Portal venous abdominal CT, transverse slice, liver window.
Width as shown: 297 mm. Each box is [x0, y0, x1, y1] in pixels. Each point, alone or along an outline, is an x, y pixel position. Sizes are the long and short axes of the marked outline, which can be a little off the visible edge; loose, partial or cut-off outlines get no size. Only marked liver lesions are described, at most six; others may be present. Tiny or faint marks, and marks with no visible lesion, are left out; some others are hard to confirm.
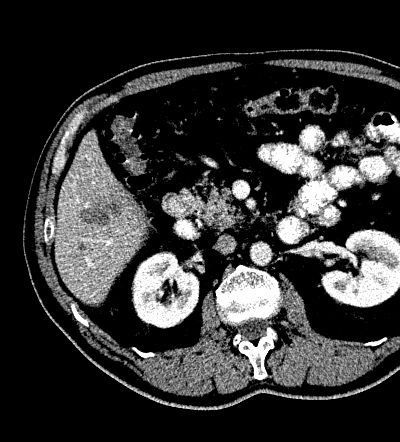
On this image: Two marked liver lesions are seen on this slice. (1) 33 by 21 mm ovoid poorly enhancing, hypoattenuating lesion in the right hepatic lobe, within [79, 196, 121, 225]. (2) Hypoattenuating focal lesion, 5 mm, in the right liver lobe, within [79, 244, 84, 249]. At this size, lesion 2 is too small to characterize. Lesion 1 measures about 50 HU against about 85 HU in the liver around it.
Impression: Two liver lesions in the right lobe, the largest 3.3 cm on this slice.